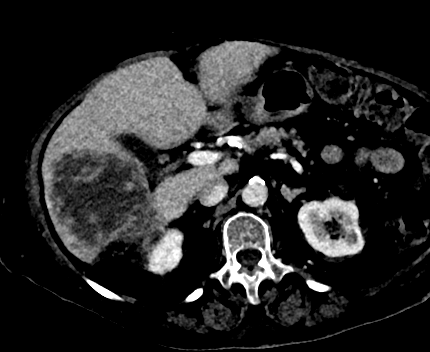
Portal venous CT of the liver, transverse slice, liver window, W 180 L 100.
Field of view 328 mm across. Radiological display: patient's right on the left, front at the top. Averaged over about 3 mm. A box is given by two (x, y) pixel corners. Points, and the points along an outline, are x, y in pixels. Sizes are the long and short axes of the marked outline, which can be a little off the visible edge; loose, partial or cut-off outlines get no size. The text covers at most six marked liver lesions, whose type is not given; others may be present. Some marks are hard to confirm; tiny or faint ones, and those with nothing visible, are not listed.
There is a large hypoattenuating lesion in the right hepatic lobe. This slice passes near its lower end. It is hypoattenuating to the liver parenchyma by about 55 HU (50 versus 105 HU). It enhances only in part, measuring from about 30 to 80 HU. Location on the image: (99, 197).